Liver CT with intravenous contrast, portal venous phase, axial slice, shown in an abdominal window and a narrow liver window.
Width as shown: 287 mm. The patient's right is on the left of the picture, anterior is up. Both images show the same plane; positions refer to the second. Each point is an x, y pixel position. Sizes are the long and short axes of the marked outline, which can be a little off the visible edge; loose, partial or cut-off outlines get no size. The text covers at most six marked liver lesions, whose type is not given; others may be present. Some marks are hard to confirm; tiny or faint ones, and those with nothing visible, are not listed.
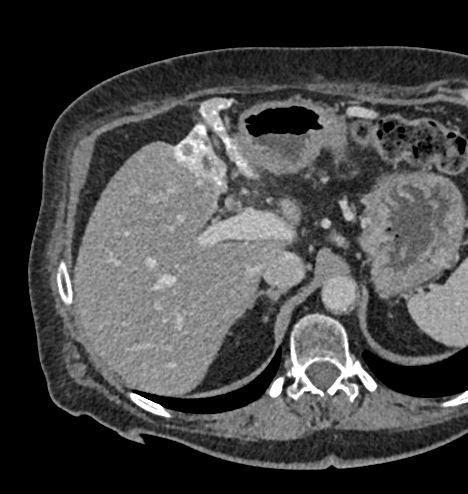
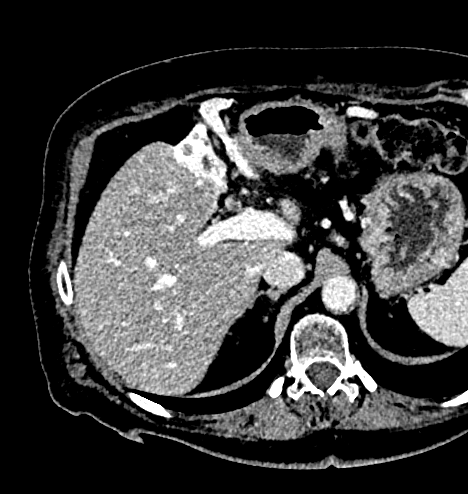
On this image: A heterogeneous mass lesion is seen in the liver, abutting the liver capsule. It is heterogeneous, ranging from about 40 to 215 HU. Position: (195, 152).
Conclusion: Heterogeneous mass lesion in the liver.